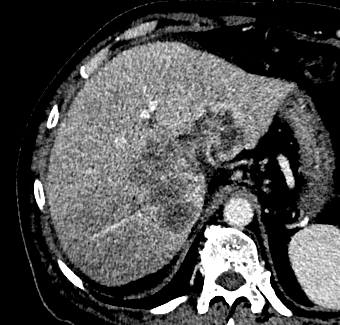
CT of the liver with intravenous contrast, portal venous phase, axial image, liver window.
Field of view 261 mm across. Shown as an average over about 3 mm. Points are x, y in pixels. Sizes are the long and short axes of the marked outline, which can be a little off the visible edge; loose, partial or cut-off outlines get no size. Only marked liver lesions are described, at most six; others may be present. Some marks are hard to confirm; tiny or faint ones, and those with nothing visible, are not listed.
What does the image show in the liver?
There is a lobulated hypoattenuating mass lesion in the liver, measuring about 102 by 60 mm overall.
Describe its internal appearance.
Its attenuation is about 60 HU; the adjacent liver is about 95 HU. It enhances only in part, measuring from about 25 to 95 HU. It could be a cluster of lesions or two adjacent lesions that have merged.